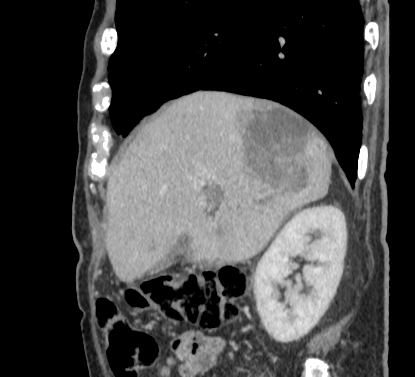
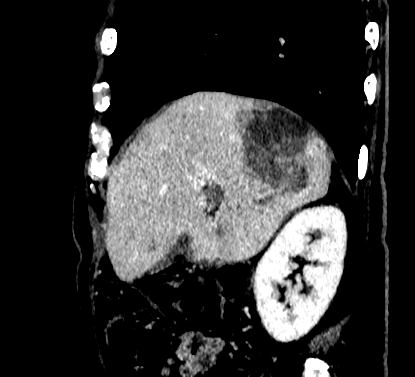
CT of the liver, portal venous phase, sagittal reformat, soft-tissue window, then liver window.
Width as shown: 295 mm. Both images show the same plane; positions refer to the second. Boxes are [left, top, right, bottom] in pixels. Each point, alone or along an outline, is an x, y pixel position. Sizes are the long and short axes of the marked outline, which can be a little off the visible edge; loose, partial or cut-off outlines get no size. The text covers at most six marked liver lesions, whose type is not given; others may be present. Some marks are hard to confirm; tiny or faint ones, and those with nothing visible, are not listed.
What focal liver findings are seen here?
Hypoattenuating mass lesion in the right lobe, subcapsular, about 7.0 x 5.5 cm.
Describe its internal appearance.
It measures about 50 HU against about 105 HU in the liver around it. It is partially enhancing, ranging from about 20 to 85 HU.
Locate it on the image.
Location on the image: [237, 101, 320, 193].